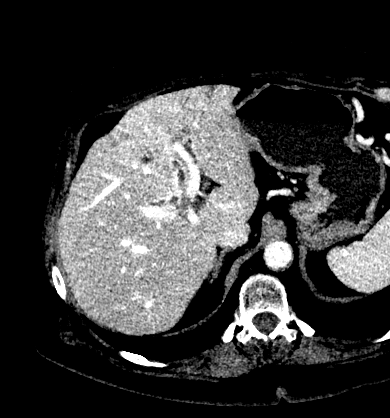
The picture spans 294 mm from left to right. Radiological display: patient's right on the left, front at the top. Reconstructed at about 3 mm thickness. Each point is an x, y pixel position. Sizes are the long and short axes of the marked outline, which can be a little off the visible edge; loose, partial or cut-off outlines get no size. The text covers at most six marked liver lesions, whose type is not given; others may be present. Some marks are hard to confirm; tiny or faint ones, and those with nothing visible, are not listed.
CT of the liver with intravenous contrast, portal venous phase, transverse slice, liver window, W 160 L 80.
Description: Two focal liver lesions are marked on this slice. (1) Hypoattenuating lesion, in the right lobe, anteriorly, at (113, 143). (2) Hypoattenuating lesion in the right liver lobe, at (145, 159).
Impression: Two liver lesions in the right lobe on this slice.